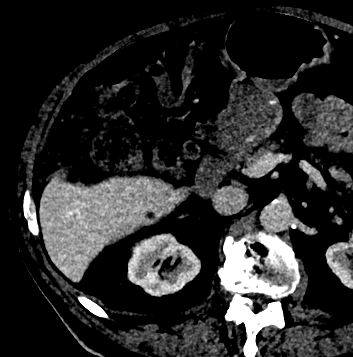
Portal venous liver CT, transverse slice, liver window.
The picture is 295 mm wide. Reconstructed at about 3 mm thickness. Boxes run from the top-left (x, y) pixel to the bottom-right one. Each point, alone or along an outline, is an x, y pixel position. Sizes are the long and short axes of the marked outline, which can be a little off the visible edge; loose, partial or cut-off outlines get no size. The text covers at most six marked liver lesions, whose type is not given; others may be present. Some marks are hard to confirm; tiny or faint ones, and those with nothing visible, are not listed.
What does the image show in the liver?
Hypoattenuating lesion in the right liver lobe, about 7 mm. At this size it is too small to characterize.
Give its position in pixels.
Location on the image: (146, 212) to (153, 218).